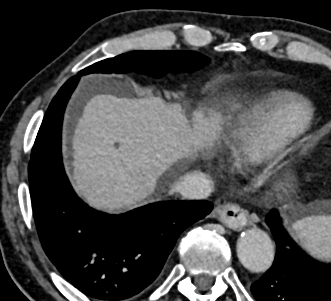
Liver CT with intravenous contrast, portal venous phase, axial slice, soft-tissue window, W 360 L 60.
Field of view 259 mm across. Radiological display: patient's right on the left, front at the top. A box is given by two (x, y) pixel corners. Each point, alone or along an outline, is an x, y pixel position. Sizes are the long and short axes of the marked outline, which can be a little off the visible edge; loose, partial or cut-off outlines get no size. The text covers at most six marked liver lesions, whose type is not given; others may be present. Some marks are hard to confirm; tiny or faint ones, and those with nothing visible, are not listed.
There is a hypoattenuating lesion in the liver, measuring about 6 mm. At this size it is too small to characterize. Its bounding box is (113, 142)-(119, 148).